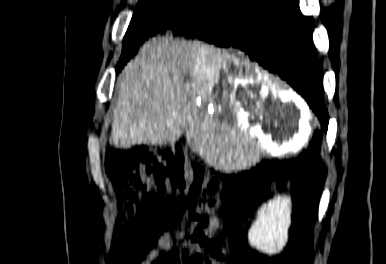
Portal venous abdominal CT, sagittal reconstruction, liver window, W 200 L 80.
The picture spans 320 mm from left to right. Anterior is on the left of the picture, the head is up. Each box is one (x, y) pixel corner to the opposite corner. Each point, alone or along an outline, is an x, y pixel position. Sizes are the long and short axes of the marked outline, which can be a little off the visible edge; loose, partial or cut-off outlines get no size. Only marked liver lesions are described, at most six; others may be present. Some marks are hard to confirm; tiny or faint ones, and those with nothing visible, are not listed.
On this image: Large lobulated heterogeneous mass lesion in the right hepatic lobe, subcapsular. It could be a cluster of lesions or two adjacent lesions that have merged. Location on the image: (245, 96).
Summary: Large lobulated heterogeneous mass lesion in the right hepatic lobe on this plane.